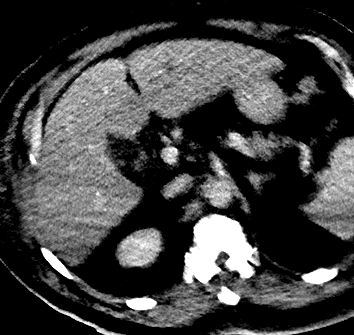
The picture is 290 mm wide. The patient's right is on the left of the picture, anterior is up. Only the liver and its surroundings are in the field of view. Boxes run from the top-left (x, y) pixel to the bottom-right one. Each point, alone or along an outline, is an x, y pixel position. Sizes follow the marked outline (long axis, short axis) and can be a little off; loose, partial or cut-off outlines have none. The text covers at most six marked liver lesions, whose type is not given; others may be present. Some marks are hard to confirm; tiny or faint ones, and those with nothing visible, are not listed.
CT abdomen, transverse slice, narrow liver window (level 60, width 180 HU).
Description: Hypoattenuating focal lesion in the liver. It lies at (168, 67).
Impression: Hypoattenuating focal lesion in the liver.